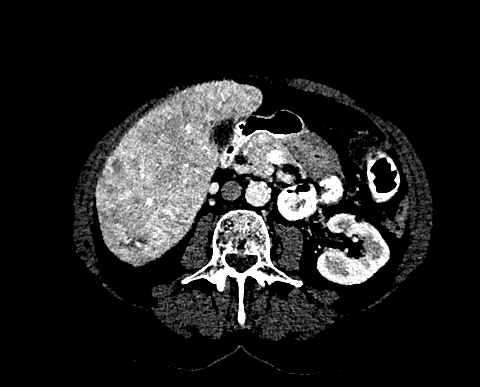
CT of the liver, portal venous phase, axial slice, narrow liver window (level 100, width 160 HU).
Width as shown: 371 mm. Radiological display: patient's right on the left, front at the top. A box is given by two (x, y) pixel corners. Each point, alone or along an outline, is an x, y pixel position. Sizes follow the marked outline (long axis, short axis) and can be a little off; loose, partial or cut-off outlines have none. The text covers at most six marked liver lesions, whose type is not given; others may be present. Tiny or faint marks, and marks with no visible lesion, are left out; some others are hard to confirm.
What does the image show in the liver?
Three focal liver lesions are marked on this slice. (1) Faintly hypoattenuating lesion, in the liver, at (174, 137). (2) Hypoattenuating lesion in the right liver lobe, posteriorly, at (141, 239). This slice passes near its lower end. (3) 11 x 9 mm hypoattenuating lesion in the right hepatic lobe, within (111, 159)-(122, 171).
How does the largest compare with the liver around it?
Lesion 1 measures about 115 HU against about 130 HU in the liver around it.